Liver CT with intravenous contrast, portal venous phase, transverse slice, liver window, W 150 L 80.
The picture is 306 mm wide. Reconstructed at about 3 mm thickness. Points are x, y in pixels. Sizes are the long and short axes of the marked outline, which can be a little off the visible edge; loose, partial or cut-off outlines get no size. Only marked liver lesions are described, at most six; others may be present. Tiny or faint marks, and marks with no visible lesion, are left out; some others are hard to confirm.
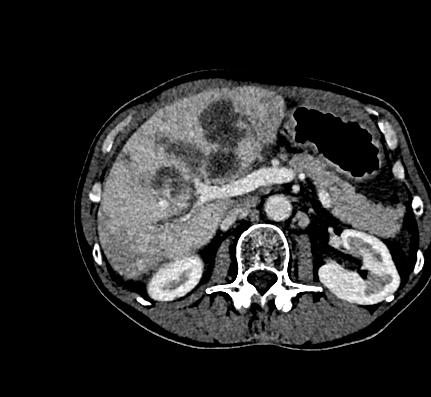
FINDINGS: This slice shows two marked liver lesions. (1) Large hypoattenuating mass lesion, in the liver, at (224, 128). (2) Hypoattenuating focal lesion, in the right liver lobe, at (126, 158). It is larger on the slices below. Lesion 1's attenuation is about 50 HU; the adjacent liver is about 90 HU. It enhances only in part, measuring from about 30 to 85 HU. It may consist of adjoining lesions.
Impression: Two liver lesions in both lobes on this slice.